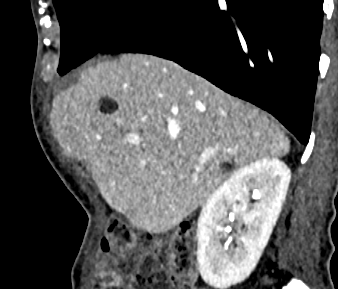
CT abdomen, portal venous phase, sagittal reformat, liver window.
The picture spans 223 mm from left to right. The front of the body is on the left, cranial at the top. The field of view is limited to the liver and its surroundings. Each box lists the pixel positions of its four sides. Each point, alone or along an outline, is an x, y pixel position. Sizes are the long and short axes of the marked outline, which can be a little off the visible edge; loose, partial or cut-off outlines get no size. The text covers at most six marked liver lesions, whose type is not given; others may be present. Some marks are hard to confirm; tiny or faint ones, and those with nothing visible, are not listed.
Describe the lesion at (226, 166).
Hypoattenuating focal lesion in the right liver lobe, posteriorly, about 9 by 7 mm. At this size it is too small to characterize.
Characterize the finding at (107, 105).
Rounded hypoattenuating lesion in the liver, about 12 by 11 mm. Its attenuation is about 30 HU; the adjacent liver is about 120 HU. Its margin is well defined.